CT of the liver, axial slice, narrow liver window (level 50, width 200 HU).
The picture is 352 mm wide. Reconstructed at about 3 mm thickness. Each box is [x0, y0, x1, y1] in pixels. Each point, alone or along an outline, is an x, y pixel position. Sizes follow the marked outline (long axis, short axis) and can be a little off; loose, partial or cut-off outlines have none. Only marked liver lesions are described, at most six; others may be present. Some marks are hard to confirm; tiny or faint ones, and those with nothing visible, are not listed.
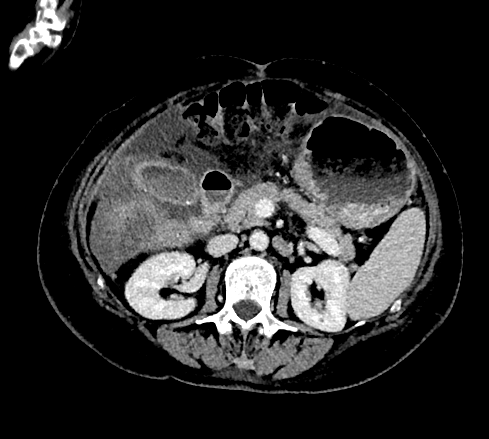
A lobulated mildly hypoattenuating lesion is seen in the right lobe, subcapsular. This slice passes near its lower end. Its attenuation is about 35 HU; the adjacent liver is about 45 HU. Its outline is notched, as when neighboring lesions touch. Position: (126, 233).